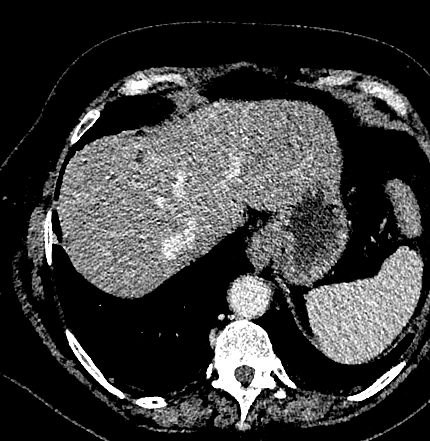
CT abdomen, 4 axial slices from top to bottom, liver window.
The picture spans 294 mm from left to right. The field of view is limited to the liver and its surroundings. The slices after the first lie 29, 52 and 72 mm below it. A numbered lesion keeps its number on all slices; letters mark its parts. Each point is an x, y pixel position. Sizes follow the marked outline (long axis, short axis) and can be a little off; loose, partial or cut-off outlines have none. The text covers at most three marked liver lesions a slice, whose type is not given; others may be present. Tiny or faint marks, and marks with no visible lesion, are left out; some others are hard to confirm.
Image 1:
(1) This slice shows a hypoattenuating lesion in the liver, about 0.8 x 0.6 cm. It is too small to characterize. It lies at (140, 155).
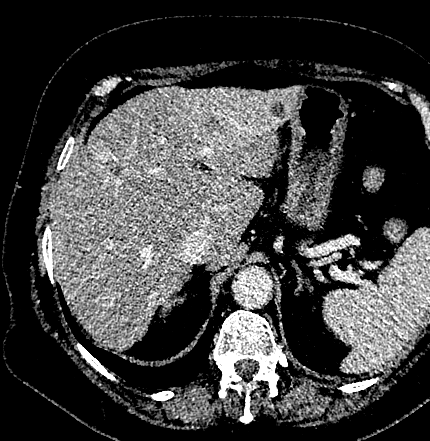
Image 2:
This slice shows at least two marked liver lesions. (2) Hypoattenuating lesion, 1.0 x 0.9 cm, in the left lobe, at (278, 109). (3) 0.6 cm hypoattenuating lesion in the right hepatic lobe, at (116, 170). At this size, lesion 3 is too small to characterize. Lesion 2 measures about 25 HU against about 65 HU in the liver around it.
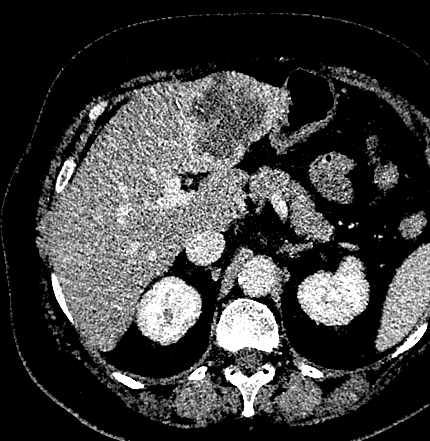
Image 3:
(4) A hypoattenuating mass lesion is seen in the left hepatic lobe; it measures about 6.0 x 4.9 cm on this slice. It is hypoattenuating to the liver parenchyma by about 40 HU (30 versus 70 HU).
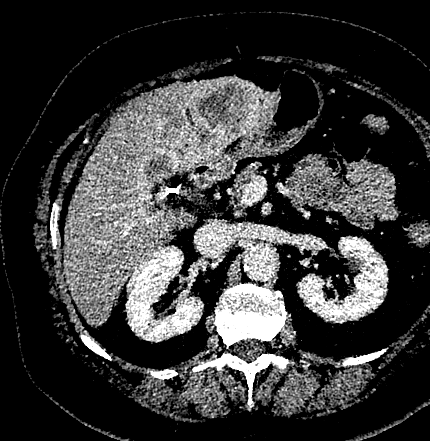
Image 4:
Two marked liver lesions are seen on this slice. (4) Hypoattenuating mass, 4.9 x 3.5 cm, in the left hepatic lobe, at (224, 109). (5) 1.9 x 1.7 cm rounded hypoattenuating lesion in the liver, at (158, 169). Lesion 4 is hypoattenuating to the liver parenchyma by about 30 HU (40 versus 70 HU).
Conclusion: The scan holds five marked liver lesions in both lobes. The largest has a longest axial diameter of 60 mm over all slices, spans 58 mm from top to bottom and holds about 68 mL.